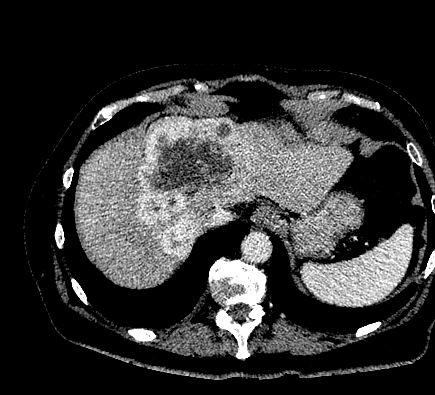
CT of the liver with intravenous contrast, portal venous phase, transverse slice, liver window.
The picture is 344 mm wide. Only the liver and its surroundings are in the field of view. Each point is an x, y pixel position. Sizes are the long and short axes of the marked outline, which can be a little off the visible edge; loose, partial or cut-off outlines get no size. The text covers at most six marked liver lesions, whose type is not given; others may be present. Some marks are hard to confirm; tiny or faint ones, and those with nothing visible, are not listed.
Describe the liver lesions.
One marked liver lesion appears as two separate parts on this slice. (1a) Large heterogeneously enhancing part, in the liver, at (186, 160). (1b) Oval hyperattenuating part, 3.1 x 2.2 cm, mainly in the right lobe, at (178, 239).
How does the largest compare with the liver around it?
Part 1a enhances only in part, measuring from about 10 to 130 HU. Its outline is notched, as when neighboring lesions touch.